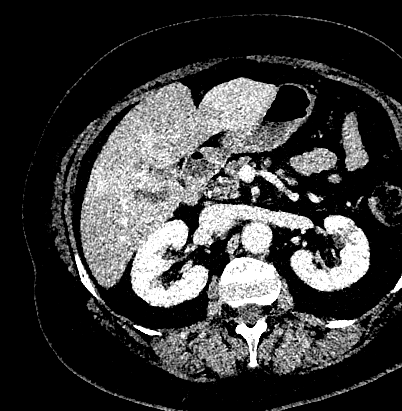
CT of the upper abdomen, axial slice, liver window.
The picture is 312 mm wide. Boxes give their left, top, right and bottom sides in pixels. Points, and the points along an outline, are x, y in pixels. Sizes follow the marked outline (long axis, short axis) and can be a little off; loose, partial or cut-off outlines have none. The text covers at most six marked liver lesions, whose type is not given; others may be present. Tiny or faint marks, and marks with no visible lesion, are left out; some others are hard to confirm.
FINDINGS: There is a hypoattenuating lesion in the right liver lobe. Its attenuation is about 30 HU; the adjacent liver is about 75 HU. Position: (159, 195).
Summary: Hypoattenuating lesion in the right liver lobe.